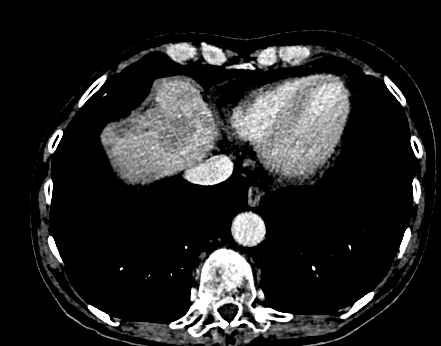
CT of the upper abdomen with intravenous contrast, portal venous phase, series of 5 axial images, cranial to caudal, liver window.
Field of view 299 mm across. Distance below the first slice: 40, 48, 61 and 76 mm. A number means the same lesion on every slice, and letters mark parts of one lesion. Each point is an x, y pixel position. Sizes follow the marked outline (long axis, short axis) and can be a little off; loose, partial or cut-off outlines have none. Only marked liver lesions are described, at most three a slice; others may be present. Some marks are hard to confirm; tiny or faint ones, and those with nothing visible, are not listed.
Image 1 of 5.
(1) This slice shows a hypoattenuating focal lesion in the liver. This slice passes near its upper end. It measures about 80 HU against about 100 HU in the liver around it. Position: (175, 136).
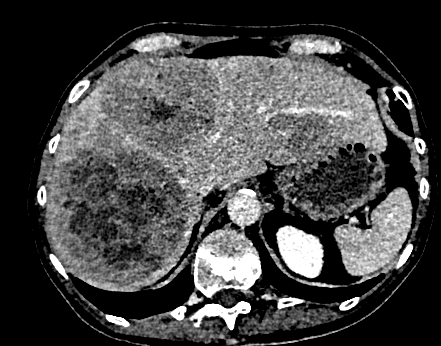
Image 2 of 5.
There are at least three marked areas on this slice; they are parts of at least two liver lesions. (1a) 96 by 86 mm rounded hypoattenuating, poorly enhancing part mainly in the right lobe, at (126, 214). (1b) 88 by 69 mm mildly hypoattenuating part in the liver, at (169, 105). (2) Hypoattenuating mass, 46 by 33 mm, in the left lobe, at (310, 135). Part 1a is hypoattenuating to the liver parenchyma by about 35 HU (50 versus 85 HU).
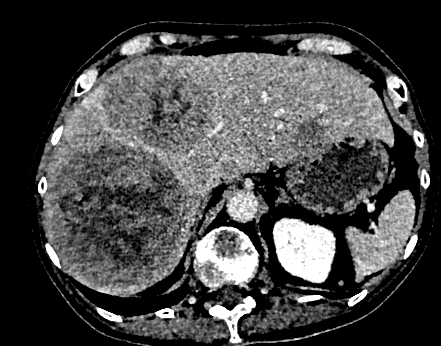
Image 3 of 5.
There are three marked areas on this slice; they are parts of two liver lesions. (1a) 101 by 90 mm poorly enhancing, hypoattenuating part mainly in the right lobe, at (121, 212). (1b) Hypoattenuating part, 77 by 55 mm, in the liver, at (155, 101). (2) 27 by 26 mm hypoattenuating lesion in the left hepatic lobe, at (311, 137). Part 1a's attenuation is about 50 HU; the adjacent liver is about 85 HU.
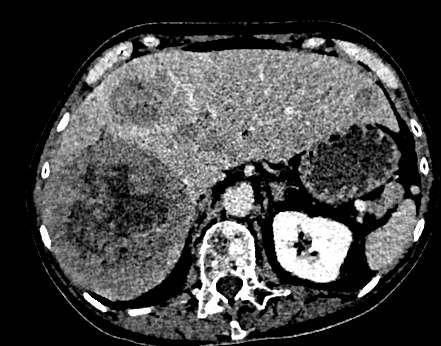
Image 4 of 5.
There are four marked areas on this slice; they are parts of three liver lesions. (1a) Large hypoattenuating part mostly in the right hepatic lobe, at (122, 210). (1b) Large hypoattenuating part, in the liver, at (138, 101). (3) Round hypoattenuating focal lesion, 18 by 16 mm, in the left liver lobe, at (367, 98). Part 1a measures about 55 HU against about 85 HU in the liver around it. It is partially enhancing, ranging from about 20 to 75 HU.
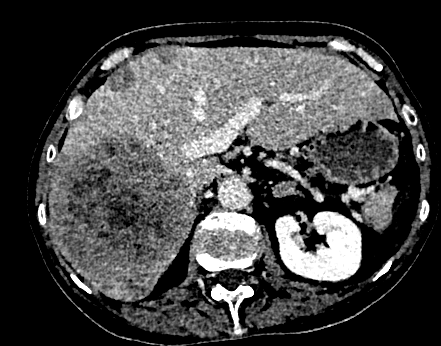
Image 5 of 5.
There are at least four marked areas on this slice; they are parts of at least two liver lesions. (1a) 102 by 86 mm hypoattenuating part mainly in the right lobe, at (118, 205). (1b) 18 by 16 mm rounded hypoattenuating part in the liver, at (121, 80). (1c) Hypoattenuating part, in the right lobe, posteriorly, at (135, 284). Part 1a's attenuation is about 55 HU; the adjacent liver is about 85 HU.
Impression: Five marked liver lesions are seen on these slices in both lobes.